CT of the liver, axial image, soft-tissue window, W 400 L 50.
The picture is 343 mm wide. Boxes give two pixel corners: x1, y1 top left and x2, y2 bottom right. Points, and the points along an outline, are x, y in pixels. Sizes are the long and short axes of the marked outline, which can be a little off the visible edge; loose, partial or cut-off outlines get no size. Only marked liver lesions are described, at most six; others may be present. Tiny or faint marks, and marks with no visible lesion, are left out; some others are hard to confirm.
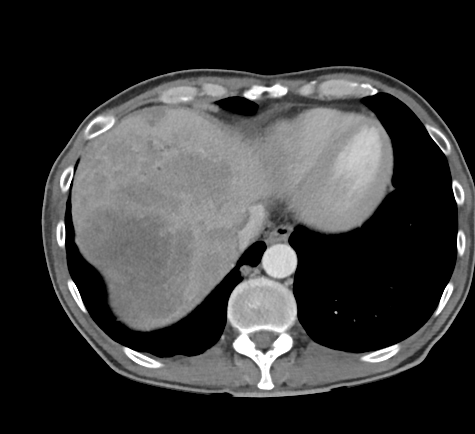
{"findings": "This slice shows at least three marked areas, which belong to at least two liver lesions. (1a) Large hypoattenuating part, mainly in the right lobe, at (133, 241). (1b) Hypoattenuating part, in the liver, at (221, 234). (2) 15 by 12 mm hypoattenuating focal lesion in the liver, within x1=146 y1=108 x2=165 y2=125.", "appearance": "Part 1a is hypoattenuating to the liver parenchyma by about 30 HU (55 versus 85 HU). It may consist of adjoining lesions.", "impression": "Multiple liver lesions. All are hypoattenuating to the liver."}